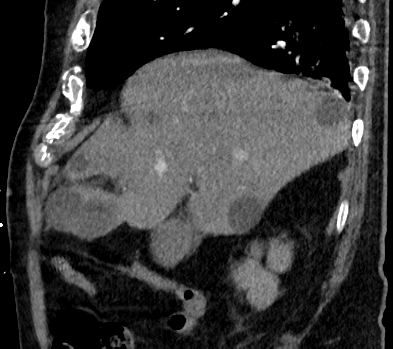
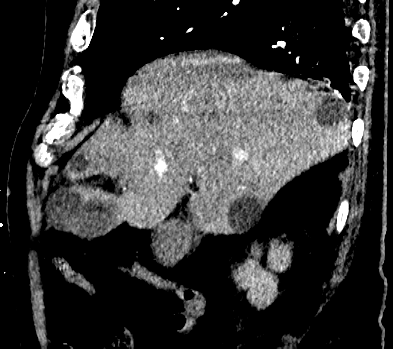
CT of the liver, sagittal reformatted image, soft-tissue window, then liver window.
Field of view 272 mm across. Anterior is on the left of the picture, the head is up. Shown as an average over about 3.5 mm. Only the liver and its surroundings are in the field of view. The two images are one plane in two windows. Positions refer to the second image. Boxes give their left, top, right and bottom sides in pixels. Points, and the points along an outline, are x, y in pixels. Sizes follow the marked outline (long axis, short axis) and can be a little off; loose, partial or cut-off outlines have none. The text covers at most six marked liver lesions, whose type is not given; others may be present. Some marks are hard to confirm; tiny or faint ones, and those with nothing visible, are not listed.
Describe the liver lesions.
This plane shows five marked liver lesions. (1) Lobulated hypoattenuating lesion mainly in the right lobe, 5.1 x 2.9 cm overall, within left=45, top=189, right=117, bottom=241. (2) Hypoattenuating focal lesion, in the right liver lobe, at (245, 212). This plane passes near its edge. (3) 2.1 x 1.9 cm rounded hypoattenuating lesion in the right hepatic lobe, toward the back, within left=316, top=97, right=343, bottom=125. (4) 1.5 x 1.2 cm hypoattenuating focal lesion in the right hepatic lobe, anteriorly, subcapsular, within left=71, top=152, right=88, bottom=171. (5) Hypoattenuating focal lesion, 1.0 x 0.8 cm, in the right lobe, within left=148, top=111, right=159, bottom=122.
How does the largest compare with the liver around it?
Lesion 1 measures about 15 HU against about 45 HU in the liver around it. Its outline is notched, as when neighboring lesions touch.